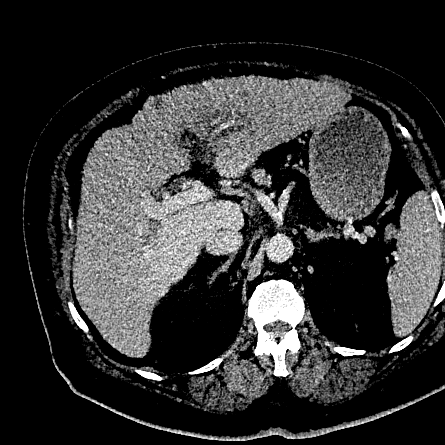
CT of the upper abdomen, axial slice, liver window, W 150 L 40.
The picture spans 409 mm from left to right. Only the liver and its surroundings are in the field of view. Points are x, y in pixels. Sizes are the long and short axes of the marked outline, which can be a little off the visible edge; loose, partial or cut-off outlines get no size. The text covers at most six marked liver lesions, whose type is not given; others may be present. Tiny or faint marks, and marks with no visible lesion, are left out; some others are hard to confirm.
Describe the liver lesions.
Two focal liver lesions are marked on this slice. (1) Focal lesion mostly in the left hepatic lobe, at (213, 123). (2) 10 by 8 mm lesion in the liver, at (158, 102).